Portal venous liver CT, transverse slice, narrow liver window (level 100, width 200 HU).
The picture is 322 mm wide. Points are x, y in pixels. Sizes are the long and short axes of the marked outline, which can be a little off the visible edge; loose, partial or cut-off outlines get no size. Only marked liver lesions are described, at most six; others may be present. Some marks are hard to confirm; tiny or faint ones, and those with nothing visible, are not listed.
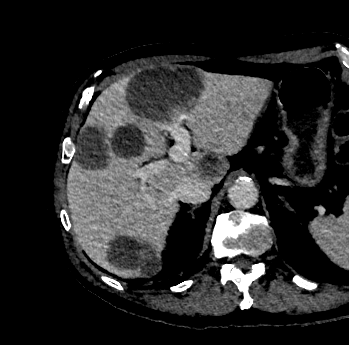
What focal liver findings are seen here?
Four focal liver lesions are marked on this slice. (1) 74 x 55 mm oval poorly enhancing, hypoattenuating lesion in the liver, at (158, 92). (2) Lobulated poorly enhancing, hypoattenuating lesion in the right lobe, 68 x 42 mm overall, at (93, 147). (3) 52 x 33 mm hypoattenuating, poorly enhancing mass in the right lobe, posteriorly, at (126, 253). (4) Hypoattenuating, poorly enhancing lesion, 28 x 24 mm, in the liver, at (210, 166).
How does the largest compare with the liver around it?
Lesion 1 is hypoattenuating to the liver parenchyma by about 65 HU (40 versus 105 HU).